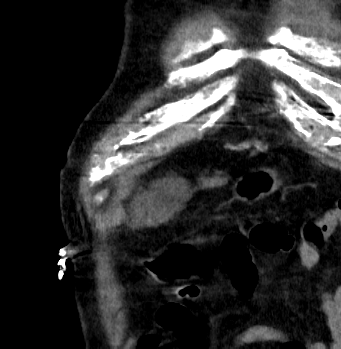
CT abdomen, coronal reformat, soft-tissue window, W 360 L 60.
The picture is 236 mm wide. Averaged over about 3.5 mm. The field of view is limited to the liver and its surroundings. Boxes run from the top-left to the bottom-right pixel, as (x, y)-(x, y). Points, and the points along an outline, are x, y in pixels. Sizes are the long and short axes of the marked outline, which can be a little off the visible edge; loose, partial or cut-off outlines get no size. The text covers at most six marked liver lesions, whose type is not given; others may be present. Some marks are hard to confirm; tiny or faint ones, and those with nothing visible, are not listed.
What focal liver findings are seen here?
This plane shows a focal lesion in the liver, about 46 x 27 mm.
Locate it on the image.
Outline: (158, 179) (182, 179) (185, 185) (186, 201) (165, 222) (157, 222) (151, 226) (133, 223) (131, 214) (127, 210) (132, 204) (132, 198) (136, 197) (137, 194) (143, 194) (147, 186) (153, 184).